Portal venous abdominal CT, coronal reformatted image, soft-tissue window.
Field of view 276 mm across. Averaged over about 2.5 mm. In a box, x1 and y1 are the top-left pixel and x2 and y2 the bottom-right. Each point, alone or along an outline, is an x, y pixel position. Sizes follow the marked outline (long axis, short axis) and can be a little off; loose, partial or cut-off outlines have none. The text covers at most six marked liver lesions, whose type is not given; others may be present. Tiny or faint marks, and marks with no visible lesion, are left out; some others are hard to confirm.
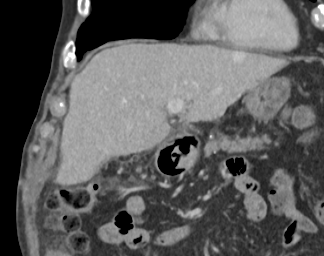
- Findings: This plane shows a hyperattenuating lesion in the liver, about 11 by 8 mm.
- Appearance: It is hyperattenuating to the liver parenchyma by about 45 HU (140 versus 95 HU).
- Position: It lies within x1=233 y1=52 x2=245 y2=60.
- Impression: Hyperattenuating lesion, 1.1 cm, in the liver.